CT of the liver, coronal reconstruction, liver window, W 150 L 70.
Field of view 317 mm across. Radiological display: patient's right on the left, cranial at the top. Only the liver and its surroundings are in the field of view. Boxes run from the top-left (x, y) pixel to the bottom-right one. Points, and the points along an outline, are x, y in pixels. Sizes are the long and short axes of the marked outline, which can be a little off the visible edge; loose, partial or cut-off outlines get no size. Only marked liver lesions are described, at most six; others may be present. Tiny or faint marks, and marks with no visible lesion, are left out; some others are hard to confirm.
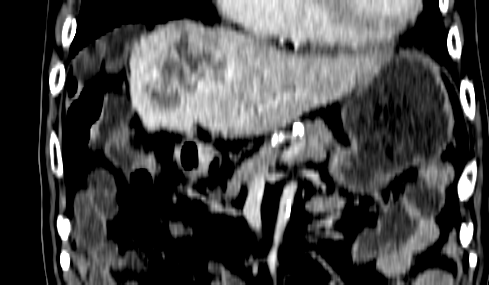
There is a large hypoattenuating mass in the liver. It is hypoattenuating to the liver parenchyma by about 20 HU (85 versus 105 HU). It is heterogeneous, ranging from about 50 to 110 HU. It may consist of adjoining lesions. It lies at (184, 53).